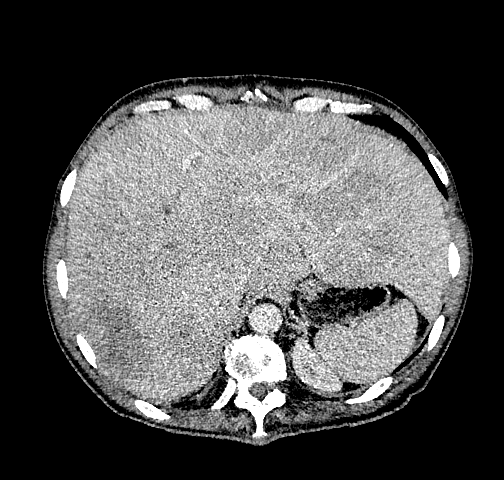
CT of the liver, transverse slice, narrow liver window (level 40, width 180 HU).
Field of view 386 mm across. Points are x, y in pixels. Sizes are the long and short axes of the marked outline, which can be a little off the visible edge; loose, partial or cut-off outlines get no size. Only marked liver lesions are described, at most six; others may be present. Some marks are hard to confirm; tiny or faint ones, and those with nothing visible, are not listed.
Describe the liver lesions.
At least six marked liver lesions are seen on this slice. (1) 58 by 38 mm oval mildly hypoattenuating mass lesion in the right hepatic lobe, posteriorly, at (111, 326). (2) Large lobulated slightly hypoattenuating lesion in the left hepatic lobe, at (329, 207). (3) 8 by 6 mm hypoattenuating lesion in the liver, at (171, 246). (4) Hypoattenuating focal lesion, 7 mm, in the liver, at (166, 210). (5) Hypoattenuating lesion in the left hepatic lobe, at (333, 141). It is larger on the slices below. (6) 5 mm hypoattenuating lesion in the right liver lobe, at (88, 255). At this size, lesions 4 and 6 are too small to characterize.
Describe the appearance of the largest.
Lesion 1 measures about 45 HU against about 60 HU in the liver around it.